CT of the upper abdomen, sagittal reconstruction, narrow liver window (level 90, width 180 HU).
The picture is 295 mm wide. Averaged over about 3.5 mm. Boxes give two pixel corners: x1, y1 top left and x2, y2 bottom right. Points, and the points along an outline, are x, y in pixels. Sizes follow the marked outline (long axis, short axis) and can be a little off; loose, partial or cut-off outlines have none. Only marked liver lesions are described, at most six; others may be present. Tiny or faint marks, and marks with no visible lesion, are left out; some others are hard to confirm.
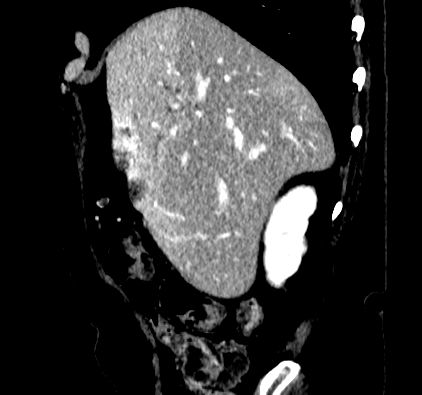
Two marked liver lesions are seen on this plane. (1) 1.4 x 1.2 cm hypoattenuating lesion in the right hepatic lobe, anteriorly, subcapsular, within x1=129 y1=180 x2=144 y2=199. (2) Hypoattenuating lesion, in the right hepatic lobe, toward the front, at (122, 156). This plane passes near its edge. Lesion 1's attenuation is about 55 HU; the adjacent liver is about 125 HU.